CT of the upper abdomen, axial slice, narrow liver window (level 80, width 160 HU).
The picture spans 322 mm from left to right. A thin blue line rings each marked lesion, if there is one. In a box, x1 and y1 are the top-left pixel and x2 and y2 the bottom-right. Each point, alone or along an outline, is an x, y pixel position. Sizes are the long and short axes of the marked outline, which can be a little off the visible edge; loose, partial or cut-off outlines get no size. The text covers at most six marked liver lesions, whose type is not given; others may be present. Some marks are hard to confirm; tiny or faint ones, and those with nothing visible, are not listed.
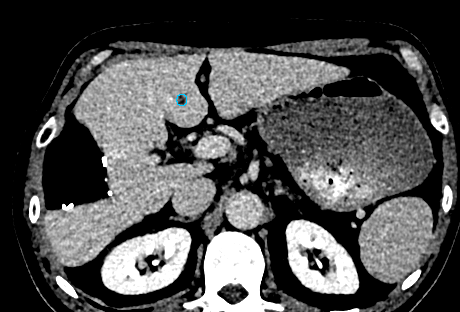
- Findings: There is a hypoattenuating lesion in the liver, measuring about 7 mm.
- Impression: Hypoattenuating lesion in the liver, up to 7 mm here.